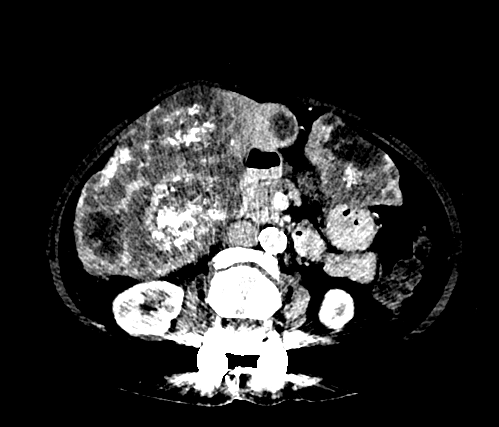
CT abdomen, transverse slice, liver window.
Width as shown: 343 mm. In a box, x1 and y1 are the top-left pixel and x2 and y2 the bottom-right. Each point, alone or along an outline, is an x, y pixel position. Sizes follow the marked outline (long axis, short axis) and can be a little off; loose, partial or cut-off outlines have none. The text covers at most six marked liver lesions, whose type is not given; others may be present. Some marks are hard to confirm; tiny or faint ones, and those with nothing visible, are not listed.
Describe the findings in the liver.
This slice shows four marked areas, which belong to two liver lesions. (1a) Ovoid heterogeneous part, 143 x 92 mm, in the liver, outline 195,81 208,81 221,90 239,120 228,147 242,168 237,185 239,209 203,251 148,275 134,267 126,248 114,261 101,258 84,242 80,230 79,221 87,209 83,202 86,188 117,150 144,129 168,96. (1b) Hypoattenuating part, 65 x 49 mm, mostly in the left hepatic lobe, abutting the liver capsule, outline 334,125 343,125 353,128 384,152 397,172 397,176 391,186 391,189 395,193 395,196 392,200 381,198 372,202 343,204 335,201 327,194 324,189 325,160 323,155 323,145 329,137. (1c) 21 x 18 mm rounded hypoattenuating part in the left hepatic lobe, subcapsular, outline 278,112 285,112 291,115 295,121 296,131 289,139 278,139 270,129 270,119. (2) Hypoattenuating lesion, in the left lobe, at (329, 121).
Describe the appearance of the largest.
Part 1a contains markedly hyperattenuating material (over 300 HU) at (171, 220).